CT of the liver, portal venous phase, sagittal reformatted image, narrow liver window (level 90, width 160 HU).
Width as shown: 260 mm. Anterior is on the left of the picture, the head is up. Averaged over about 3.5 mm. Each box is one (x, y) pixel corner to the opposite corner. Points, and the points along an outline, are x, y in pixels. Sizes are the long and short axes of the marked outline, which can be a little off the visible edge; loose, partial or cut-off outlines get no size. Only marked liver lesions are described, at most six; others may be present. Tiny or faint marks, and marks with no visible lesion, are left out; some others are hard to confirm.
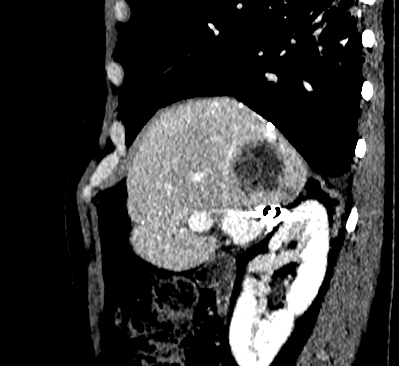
On this image: Hypoattenuating, poorly enhancing lesion in the right lobe, toward the back, about 37 by 33 mm. It is hypoattenuating to the liver parenchyma by about 65 HU (50 versus 115 HU). Its edge follows 262,139 265,139 276,146 283,162 283,172 279,179 279,184 274,191 245,192 240,188 239,181 233,171 233,162 245,144 251,143 252,141 261,141.
Summary: Hypoattenuating, poorly enhancing lesion in the right lobe, up to 3.7 cm here.